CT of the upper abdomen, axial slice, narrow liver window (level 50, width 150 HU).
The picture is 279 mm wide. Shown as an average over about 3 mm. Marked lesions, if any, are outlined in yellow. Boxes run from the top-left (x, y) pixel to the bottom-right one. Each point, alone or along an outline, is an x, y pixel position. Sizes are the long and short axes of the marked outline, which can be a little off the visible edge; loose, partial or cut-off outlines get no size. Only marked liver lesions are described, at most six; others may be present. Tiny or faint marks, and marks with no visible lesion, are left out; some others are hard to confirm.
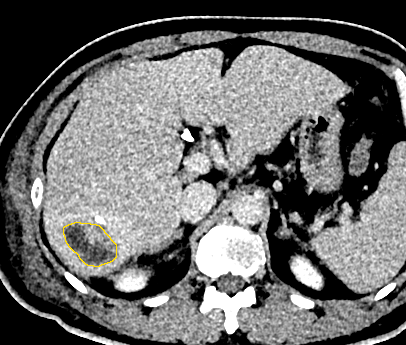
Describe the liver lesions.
Ovoid hypoattenuating mass in the right lobe, toward the back, about 40 x 25 mm.
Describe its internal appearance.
It measures about 30 HU against about 85 HU in the liver around it. Its attenuation is heterogeneous, from about 10 to 80 HU.